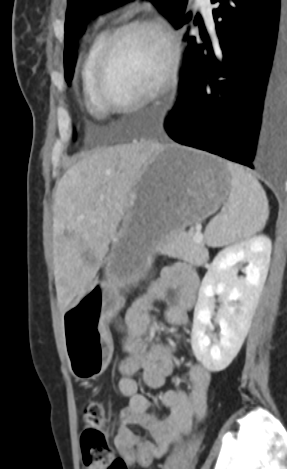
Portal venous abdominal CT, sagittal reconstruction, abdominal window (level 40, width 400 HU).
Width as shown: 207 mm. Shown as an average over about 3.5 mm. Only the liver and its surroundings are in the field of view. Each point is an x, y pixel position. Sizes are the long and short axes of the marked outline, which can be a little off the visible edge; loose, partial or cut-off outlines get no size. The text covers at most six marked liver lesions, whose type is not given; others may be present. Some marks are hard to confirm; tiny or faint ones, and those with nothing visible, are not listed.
FINDINGS: At least two marked liver lesions are seen on this plane. (1) Oval hypoattenuating, poorly enhancing focal lesion, 1.5 x 1.1 cm, in the left lobe, at (88, 256). (2) Hypoattenuating focal lesion, in the left liver lobe, at (66, 235). Lesion 1's attenuation is about 55 HU; the adjacent liver is about 95 HU.
Summary: Multiple liver lesions in the left lobe.